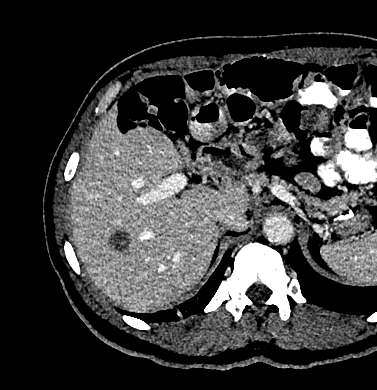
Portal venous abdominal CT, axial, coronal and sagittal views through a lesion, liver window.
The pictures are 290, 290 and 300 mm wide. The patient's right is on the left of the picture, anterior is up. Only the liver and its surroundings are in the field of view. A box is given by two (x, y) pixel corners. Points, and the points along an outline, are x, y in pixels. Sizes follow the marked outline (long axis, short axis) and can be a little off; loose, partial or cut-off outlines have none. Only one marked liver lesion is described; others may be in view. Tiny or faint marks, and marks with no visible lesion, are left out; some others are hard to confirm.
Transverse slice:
There is a rounded poorly enhancing, hypoattenuating lesion in the right lobe, measuring about 1.7 x 1.7 cm. It measures about 50 HU against about 115 HU in the liver around it. It is well defined. Location on the image: (109, 230)-(130, 251).
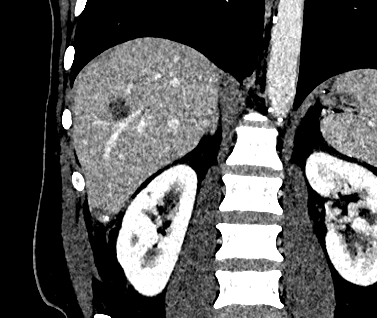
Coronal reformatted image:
1.8 x 1.7 cm. Location on the image: (109, 97)-(130, 119).
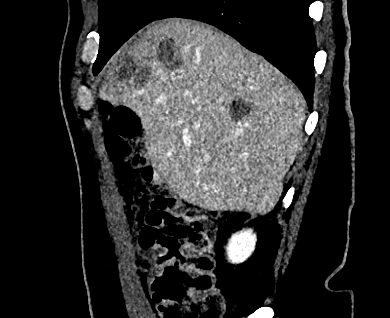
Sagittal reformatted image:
1.8 x 1.6 cm. Location on the image: (230, 97)-(251, 120).
Impression: The lesion is 1.7 x 1.7 x 1.8 cm in extent (transverse x anteroposterior x craniocaudal), about 2.4 mL.